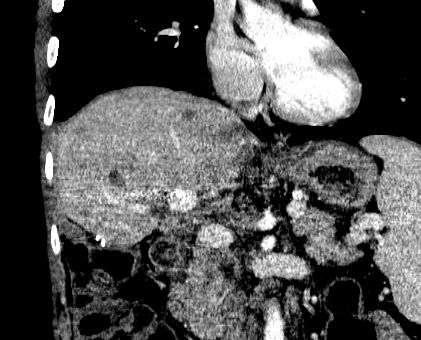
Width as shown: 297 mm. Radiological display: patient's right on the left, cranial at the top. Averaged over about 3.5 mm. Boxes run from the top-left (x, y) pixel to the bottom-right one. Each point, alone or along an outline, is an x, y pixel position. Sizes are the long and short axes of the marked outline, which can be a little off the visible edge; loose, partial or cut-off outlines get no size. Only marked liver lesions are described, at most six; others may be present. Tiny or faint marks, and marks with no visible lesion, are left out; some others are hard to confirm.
CT abdomen, portal venous phase, coronal reformatted image, narrow liver window (level 80, width 150 HU).
Three marked liver lesions are seen on this plane. (1) Hypoattenuating lesion, in the liver, at (226, 135). Only its margin lies in this plane. (2) Ovoid hypoattenuating, poorly enhancing lesion, 1.1 x 0.8 cm, in the liver, outline 113,172 119,174 122,180 120,185 115,185 110,181 109,176 110,173. (3) 0.9 x 0.6 cm hypoattenuating focal lesion in the liver, outline 185,111 192,111 194,114 191,118 184,118 183,113. At this size, lesion 3 is too small to characterize. Lesion 1 is hypoattenuating to the liver parenchyma by about 25 HU (60 versus 85 HU).